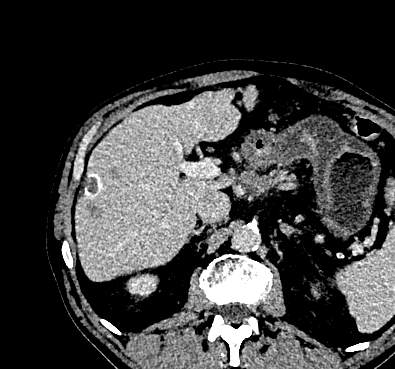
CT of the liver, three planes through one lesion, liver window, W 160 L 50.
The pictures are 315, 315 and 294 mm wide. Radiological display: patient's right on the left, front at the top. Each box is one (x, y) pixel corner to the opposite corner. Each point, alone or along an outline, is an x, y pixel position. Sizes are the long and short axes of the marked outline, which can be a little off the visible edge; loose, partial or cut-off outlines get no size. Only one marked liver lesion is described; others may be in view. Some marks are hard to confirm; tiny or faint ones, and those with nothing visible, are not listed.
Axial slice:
This slice shows a hypoattenuating lesion in the right lobe. Its attenuation is about 35 HU; the adjacent liver is about 75 HU. Location on the image: (92, 185).
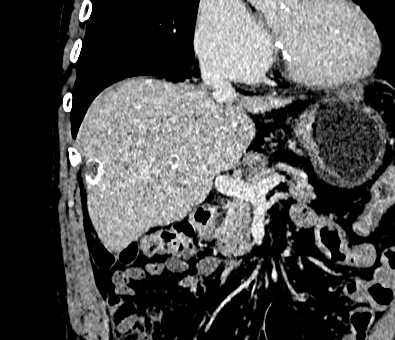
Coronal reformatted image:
Location on the image: (92, 168).
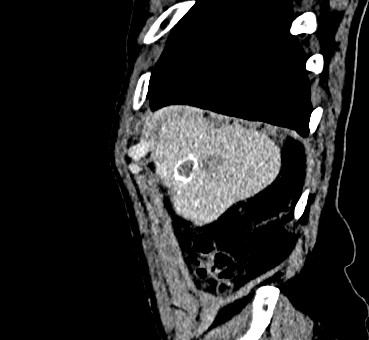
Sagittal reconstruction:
Position: (185, 169).
Impression: Hypoattenuating lesion in the right lobe.